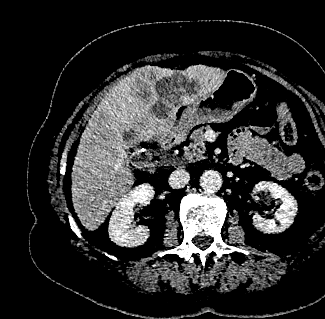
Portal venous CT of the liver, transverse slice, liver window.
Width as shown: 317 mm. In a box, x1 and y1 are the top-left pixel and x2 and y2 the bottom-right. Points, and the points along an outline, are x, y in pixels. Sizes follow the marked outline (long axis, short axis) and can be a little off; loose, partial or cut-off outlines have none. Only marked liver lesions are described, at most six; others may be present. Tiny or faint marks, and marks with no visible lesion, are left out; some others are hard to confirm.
On this image: This slice shows three marked liver lesions. (1) Large hypoattenuating, poorly enhancing mass lesion, mostly in the left hepatic lobe, at (167, 93). (2) Poorly enhancing, hypoattenuating lesion, in the right hepatic lobe, at (131, 136). (3) Hypoattenuating lesion, in the right hepatic lobe, anteriorly, at (101, 116). This slice passes near its lower end. Lesion 1's attenuation is about 45 HU; the adjacent liver is about 80 HU.
Impression: Multiple liver lesions in both lobes. All are hypoattenuating to the liver.